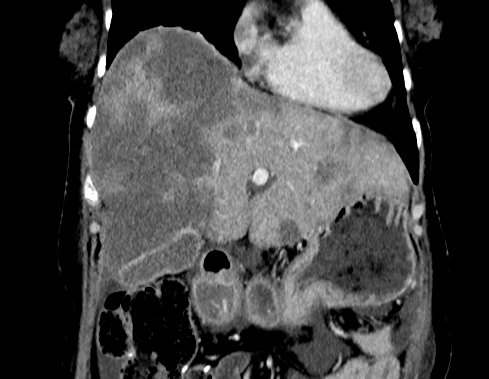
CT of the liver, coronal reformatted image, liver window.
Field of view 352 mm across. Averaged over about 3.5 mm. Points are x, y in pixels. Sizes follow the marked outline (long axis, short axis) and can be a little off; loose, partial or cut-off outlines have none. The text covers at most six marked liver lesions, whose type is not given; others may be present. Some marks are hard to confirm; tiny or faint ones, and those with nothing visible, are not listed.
{"findings": "Three focal liver lesions are marked on this plane. (1) Large hypoattenuating lesion in the liver, at (159, 163). (2) Lesion in the left lobe, at (352, 143). (3) Rounded hypoattenuating lesion, 1.8 x 1.6 cm, in the left lobe, at (288, 231).", "appearance": "Lesion 1's attenuation is about 30 HU; the adjacent liver is about 55 HU. Its outline is notched, as when neighboring lesions touch.", "impression": "Multiple liver lesions in both lobes."}